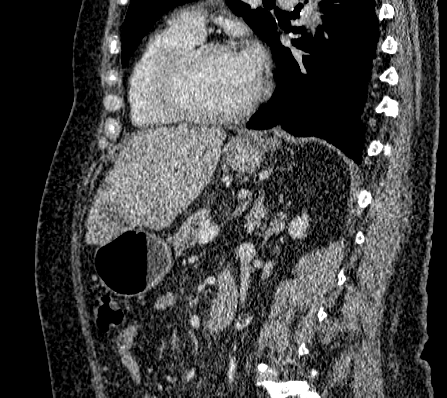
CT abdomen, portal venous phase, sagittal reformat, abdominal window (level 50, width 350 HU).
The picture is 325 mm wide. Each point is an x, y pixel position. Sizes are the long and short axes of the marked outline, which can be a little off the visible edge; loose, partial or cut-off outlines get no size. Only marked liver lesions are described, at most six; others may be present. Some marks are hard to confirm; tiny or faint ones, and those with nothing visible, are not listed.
On this image: There is a rounded poorly enhancing, hypoattenuating lesion in the left liver lobe, measuring about 2.0 x 1.8 cm. Its attenuation is about 35 HU; the adjacent liver is about 85 HU. It lies at (112, 212).
Conclusion: Rounded poorly enhancing, hypoattenuating lesion, 2.0 cm, in the left liver lobe.